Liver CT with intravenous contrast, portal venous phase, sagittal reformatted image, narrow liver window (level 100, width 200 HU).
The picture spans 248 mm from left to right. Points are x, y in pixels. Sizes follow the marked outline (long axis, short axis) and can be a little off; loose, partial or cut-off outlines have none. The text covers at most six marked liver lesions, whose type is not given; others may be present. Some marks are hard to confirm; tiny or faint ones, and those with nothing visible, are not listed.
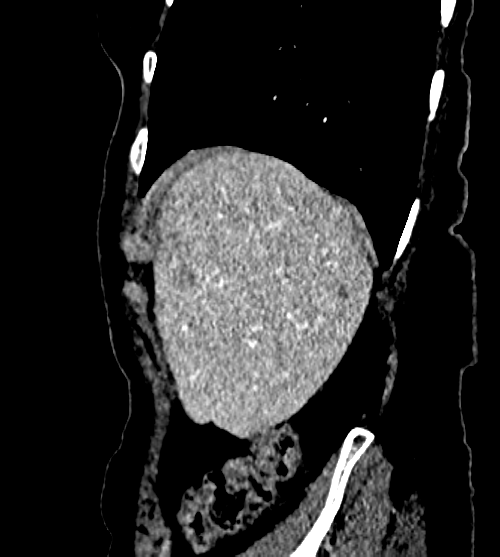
- Findings: Two focal liver lesions are marked on this plane. (1) Hypoattenuating focal lesion in the right liver lobe, at (182, 274). (2) 6 mm hypoattenuating lesion in the right lobe, at (342, 292). Lesion 2 is too small to characterize.
- Appearance: Lesion 1 is hypoattenuating to the liver parenchyma by about 25 HU (100 versus 125 HU).
- Impression: Multiple liver lesions in the right lobe.